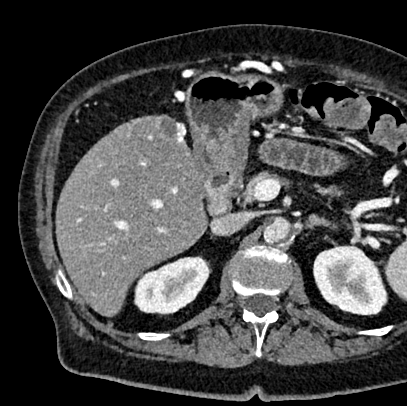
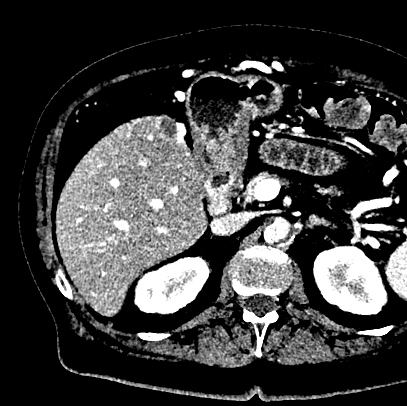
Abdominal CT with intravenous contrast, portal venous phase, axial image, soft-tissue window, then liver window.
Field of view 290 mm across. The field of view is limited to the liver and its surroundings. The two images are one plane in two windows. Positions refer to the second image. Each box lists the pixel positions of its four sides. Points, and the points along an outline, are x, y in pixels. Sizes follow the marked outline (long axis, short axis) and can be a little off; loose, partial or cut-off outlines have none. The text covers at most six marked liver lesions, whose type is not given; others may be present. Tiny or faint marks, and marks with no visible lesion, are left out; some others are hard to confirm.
Description: A hypoattenuating lesion is seen in the liver, subcapsular; it measures about 14 x 12 mm on this slice. Its attenuation is about 40 HU; the adjacent liver is about 75 HU. Its bounding box is left=161, top=118, right=177, bottom=136.
Impression: Hypoattenuating lesion in the liver, up to 1.4 cm here.